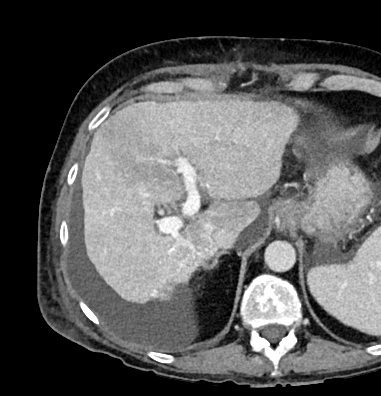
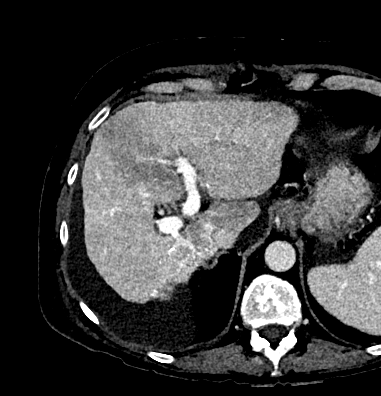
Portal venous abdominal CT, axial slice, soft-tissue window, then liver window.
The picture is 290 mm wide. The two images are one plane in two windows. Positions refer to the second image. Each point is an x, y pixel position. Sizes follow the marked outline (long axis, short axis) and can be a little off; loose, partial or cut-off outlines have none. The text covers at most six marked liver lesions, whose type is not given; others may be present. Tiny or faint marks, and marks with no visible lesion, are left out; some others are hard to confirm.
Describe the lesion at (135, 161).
Large faintly hypoattenuating mass mostly in the right hepatic lobe. Its attenuation is about 105 HU; the adjacent liver is about 120 HU. It may consist of adjoining lesions.
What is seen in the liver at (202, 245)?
Hypoattenuating lesion in the right hepatic lobe. This slice passes near its lower end.